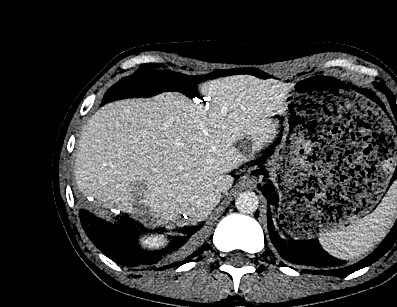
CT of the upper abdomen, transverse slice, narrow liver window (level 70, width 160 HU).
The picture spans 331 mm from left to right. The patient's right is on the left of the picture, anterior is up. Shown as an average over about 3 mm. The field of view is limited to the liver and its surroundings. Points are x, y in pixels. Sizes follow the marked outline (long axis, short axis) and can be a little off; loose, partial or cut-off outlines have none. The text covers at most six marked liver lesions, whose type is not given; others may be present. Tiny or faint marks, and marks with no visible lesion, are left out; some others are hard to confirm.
{"findings": "There are three marked areas on this slice; they are parts of two liver lesions. (1) Round hypoattenuating focal lesion, 18 by 17 mm, in the liver, at (245, 145). (2a) Hypoattenuating part, in the right hepatic lobe, toward the back, at (138, 189). This slice passes near its lower end. (2b) Hypoattenuating part, in the right lobe, toward the back, at (149, 219). It is larger on the slices above.", "appearance": "Lesion 1 is hypoattenuating to the liver parenchyma by about 45 HU (55 versus 100 HU).", "impression": "Multiple liver lesions. All are hypoattenuating to the liver."}